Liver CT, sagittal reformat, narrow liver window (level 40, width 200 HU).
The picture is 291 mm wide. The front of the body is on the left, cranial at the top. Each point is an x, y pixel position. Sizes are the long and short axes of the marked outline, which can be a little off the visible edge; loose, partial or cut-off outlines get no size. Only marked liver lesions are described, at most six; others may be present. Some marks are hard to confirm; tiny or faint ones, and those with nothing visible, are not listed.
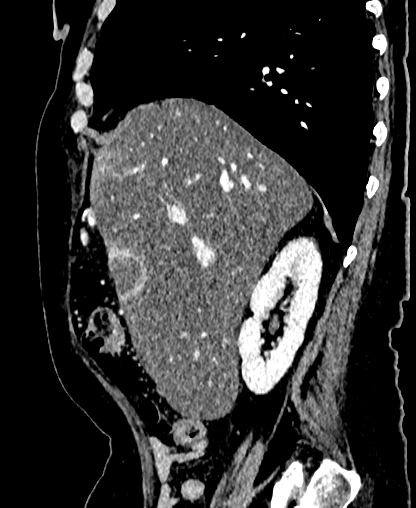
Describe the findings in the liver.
Almost isoattenuating lesion in the liver, subcapsular, about 28 x 24 mm.
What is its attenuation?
It measures about 35 HU against about 40 HU in the liver around it.